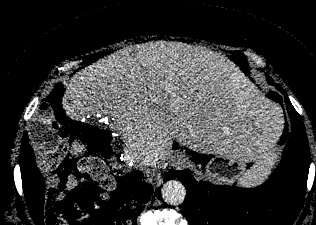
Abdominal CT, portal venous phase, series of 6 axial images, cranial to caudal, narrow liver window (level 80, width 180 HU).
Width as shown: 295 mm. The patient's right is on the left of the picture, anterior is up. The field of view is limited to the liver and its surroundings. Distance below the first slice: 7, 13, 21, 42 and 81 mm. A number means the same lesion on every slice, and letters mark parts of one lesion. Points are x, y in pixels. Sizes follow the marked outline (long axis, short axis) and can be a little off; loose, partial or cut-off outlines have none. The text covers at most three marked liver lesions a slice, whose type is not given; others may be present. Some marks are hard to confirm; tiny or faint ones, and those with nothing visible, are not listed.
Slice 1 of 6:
(1) This slice shows a hypoattenuating focal lesion in the liver, about 1.0 x 0.8 cm. It measures about 65 HU against about 90 HU in the liver around it. Location on the image: (133, 52).
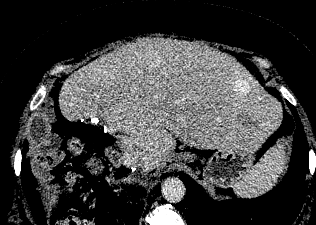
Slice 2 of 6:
This slice shows two marked liver lesions. (2) Hypoattenuating focal lesion, 2.0 x 1.4 cm, in the liver, at (246, 120). (3) Round hyperattenuating lesion, 1.6 x 1.5 cm, in the liver, at (242, 88). Lesion 2 measures about 70 HU against about 95 HU in the liver around it.
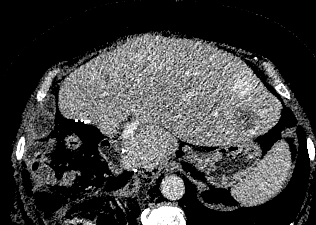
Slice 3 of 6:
Three marked liver lesions are seen on this slice. (2) 2.3 x 2.1 cm hypoattenuating lesion in the liver, at (245, 118). (3) Hyperattenuating lesion in the liver, at (240, 87). (4) 0.6 cm hypoattenuating lesion in the liver, at (106, 78). Lesion 4 is too small to characterize. Lesion 2 is hypoattenuating to the liver parenchyma by about 30 HU (65 versus 95 HU).
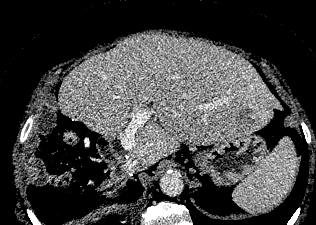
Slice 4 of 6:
(2) Hypoattenuating lesion in the liver, about 1.9 x 1.8 cm. It measures about 70 HU against about 90 HU in the liver around it.
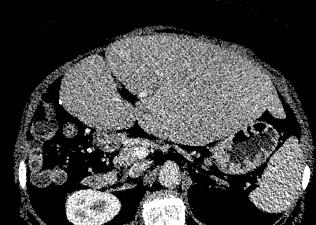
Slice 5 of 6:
No liver lesion is outlined on this slice.
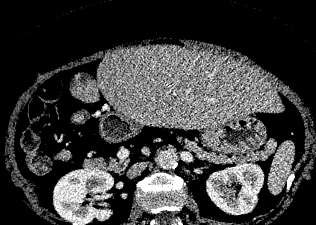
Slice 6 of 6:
(5) This slice shows a hypoattenuating lesion in the liver, subcapsular. Location on the image: (83, 78).
Impression: Five liver lesions are marked in the scan. The largest has a longest axial diameter of 23 mm over all slices, spans 28 mm from top to bottom and holds about 6 mL.